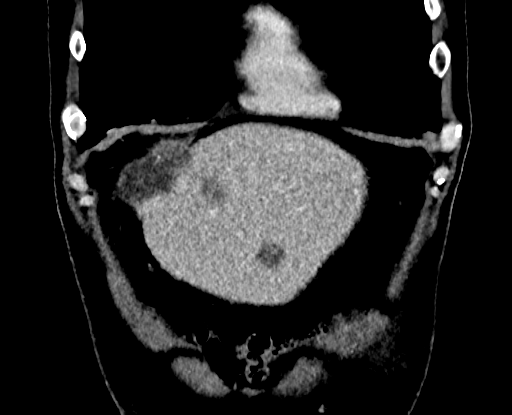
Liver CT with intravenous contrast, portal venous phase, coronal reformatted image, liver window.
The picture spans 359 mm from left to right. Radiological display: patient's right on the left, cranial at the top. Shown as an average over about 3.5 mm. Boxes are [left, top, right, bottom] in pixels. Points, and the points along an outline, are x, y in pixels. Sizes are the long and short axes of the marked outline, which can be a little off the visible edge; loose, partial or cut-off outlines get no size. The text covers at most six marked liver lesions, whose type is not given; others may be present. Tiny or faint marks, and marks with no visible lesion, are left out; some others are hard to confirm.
This plane shows three marked areas, which belong to two liver lesions. (1a) Lobulated poorly enhancing, hypoattenuating part in the liver, at (145, 178). Only its margin lies in this plane. (2) 2.1 x 1.9 cm hypoattenuating, poorly enhancing lesion in the left hepatic lobe, outline 264,242 275,242 276,244 280,245 284,251 284,260 281,266 277,267 276,269 268,269 257,259 258,251. (1b) Ovoid hypoattenuating part in the left hepatic lobe, at (215, 192). Only its margin lies in this plane. Part 1a's attenuation is about 40 HU; the adjacent liver is about 95 HU. Its outline is notched, as when neighboring lesions touch.